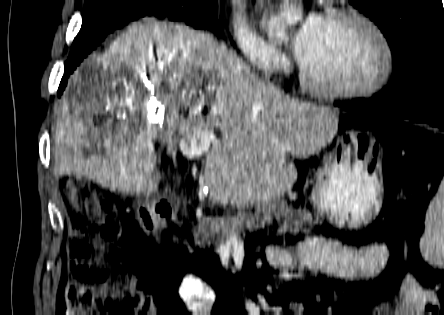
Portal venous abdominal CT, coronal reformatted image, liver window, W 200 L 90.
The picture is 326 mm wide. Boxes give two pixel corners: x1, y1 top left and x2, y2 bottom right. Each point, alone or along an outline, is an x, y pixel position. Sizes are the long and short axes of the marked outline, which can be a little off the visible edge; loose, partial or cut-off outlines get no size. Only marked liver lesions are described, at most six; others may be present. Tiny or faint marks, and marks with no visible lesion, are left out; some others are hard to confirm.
Description: This plane shows at least two marked liver lesions. (1) Large hypoattenuating lesion, in the right liver lobe, at (112, 113). (2) Hypoattenuating mass lesion, in the liver, at (193, 98). Lesion 1 is hypoattenuating to the liver parenchyma by about 30 HU (75 versus 105 HU). It shows heterogeneous contrast enhancement, from about 45 to 125 HU.
Impression: Multiple liver lesions.